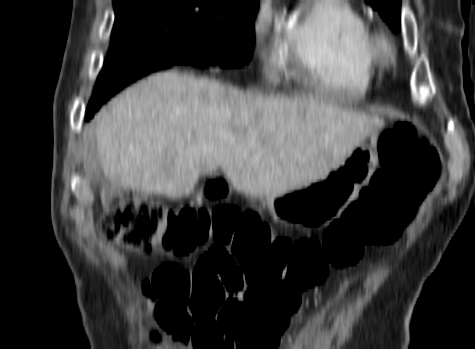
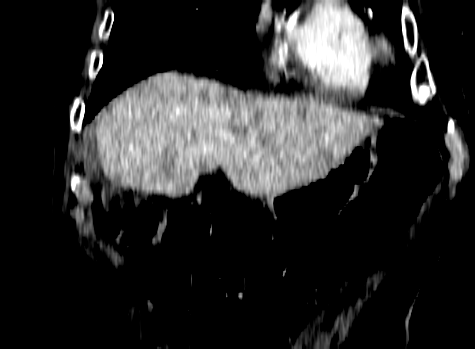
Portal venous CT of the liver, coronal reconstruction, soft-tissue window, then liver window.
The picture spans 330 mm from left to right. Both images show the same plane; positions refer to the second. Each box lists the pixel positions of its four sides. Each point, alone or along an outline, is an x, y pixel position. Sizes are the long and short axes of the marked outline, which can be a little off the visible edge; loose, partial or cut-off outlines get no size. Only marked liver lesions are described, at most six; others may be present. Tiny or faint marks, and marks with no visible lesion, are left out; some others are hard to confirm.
Description: There are at least four marked areas on this plane; they are parts of at least three liver lesions. (1) Hypoattenuating lesion, 22 x 12 mm, in the liver, within left=160, top=147, right=177, bottom=175. (2a) Hypoattenuating part in the left liver lobe, at (233, 100). (3) Hypoattenuating lesion, 11 x 8 mm, in the left lobe, within left=251, top=111, right=262, bottom=125. (2b) 11 x 6 mm oval hypoattenuating part in the left hepatic lobe, within left=200, top=86, right=208, bottom=100. Lesion 1 is hypoattenuating to the liver parenchyma by about 20 HU (85 versus 105 HU).
Summary: Multiple liver lesions. All are hypoattenuating to the liver.